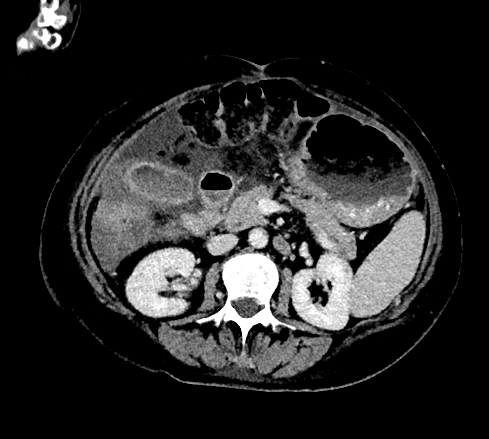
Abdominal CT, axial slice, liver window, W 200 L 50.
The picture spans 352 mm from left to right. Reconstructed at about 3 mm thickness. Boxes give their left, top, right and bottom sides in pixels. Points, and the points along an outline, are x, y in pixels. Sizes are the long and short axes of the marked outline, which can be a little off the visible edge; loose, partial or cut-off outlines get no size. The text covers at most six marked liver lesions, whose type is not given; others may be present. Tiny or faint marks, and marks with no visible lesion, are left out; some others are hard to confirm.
Findings: Lobulated almost isoattenuating lesion in the right hepatic lobe, abutting the liver capsule. It is larger on the slices above. It measures about 40 HU against about 45 HU in the liver around it. It may consist of adjoining lesions. It lies at (126, 233).
Conclusion: Lobulated almost isoattenuating lesion in the right hepatic lobe on this slice.